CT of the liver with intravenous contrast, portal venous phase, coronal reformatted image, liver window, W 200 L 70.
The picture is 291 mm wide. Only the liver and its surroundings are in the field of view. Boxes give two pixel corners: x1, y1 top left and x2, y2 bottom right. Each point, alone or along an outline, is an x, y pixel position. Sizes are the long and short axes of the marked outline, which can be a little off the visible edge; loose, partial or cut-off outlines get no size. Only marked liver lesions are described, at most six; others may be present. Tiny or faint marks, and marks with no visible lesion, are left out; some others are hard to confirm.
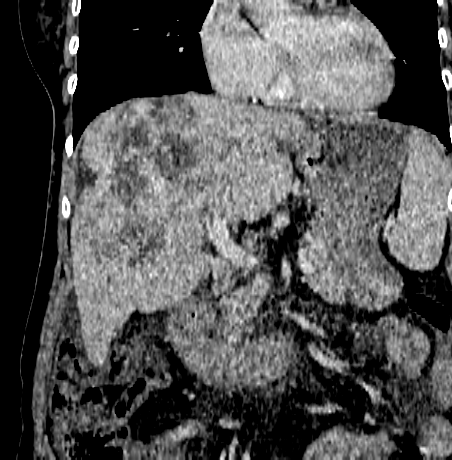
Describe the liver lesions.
Large hypoattenuating mass lesion in the right lobe.
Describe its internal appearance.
Its attenuation is about 60 HU; the adjacent liver is about 90 HU. It is partially enhancing, ranging from about 25 to 100 HU. Its outline is notched, as when neighboring lesions touch.
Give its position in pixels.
It lies at (159, 147).